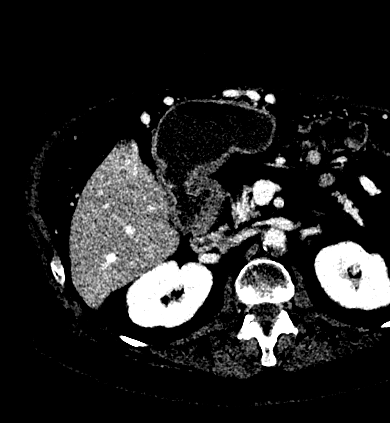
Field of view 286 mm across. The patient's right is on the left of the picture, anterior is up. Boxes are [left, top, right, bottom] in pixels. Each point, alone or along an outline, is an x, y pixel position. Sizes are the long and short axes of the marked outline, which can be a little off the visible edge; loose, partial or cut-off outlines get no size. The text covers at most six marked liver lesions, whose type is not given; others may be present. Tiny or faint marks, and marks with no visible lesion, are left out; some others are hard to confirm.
Portal venous liver CT, axial slice, narrow liver window (level 100, width 150 HU).
- Findings: This slice shows a hypoattenuating lesion in the right liver lobe, toward the front, abutting the liver capsule. It is larger on the slices above.
- Position: (126, 144).
- Impression: Hypoattenuating lesion in the right liver lobe.